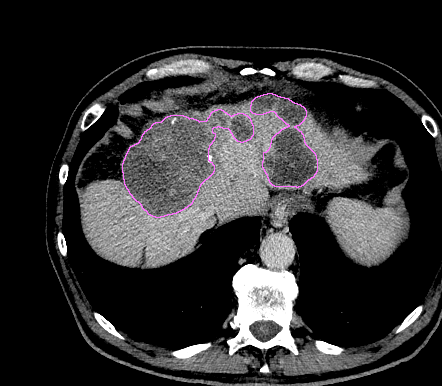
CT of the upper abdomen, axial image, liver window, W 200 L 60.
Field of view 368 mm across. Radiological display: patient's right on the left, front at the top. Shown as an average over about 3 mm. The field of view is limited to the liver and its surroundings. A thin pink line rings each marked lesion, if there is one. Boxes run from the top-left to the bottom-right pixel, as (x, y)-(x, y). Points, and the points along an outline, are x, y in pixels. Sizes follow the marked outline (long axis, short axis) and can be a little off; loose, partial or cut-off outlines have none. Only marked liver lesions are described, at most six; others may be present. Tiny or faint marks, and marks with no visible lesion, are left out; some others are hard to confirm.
Findings: This slice shows two marked areas that join into one lesion outside it. (1a) Hypoattenuating part, 11.7 x 7.1 cm overall, in the liver, at (163, 172). (1b) Hypoattenuating part in the left lobe, 8.2 x 4.3 cm overall, at (289, 162). Part 1a is hypoattenuating to the liver parenchyma by about 40 HU (40 versus 80 HU). It could be a cluster of lesions or two adjacent lesions that have merged.